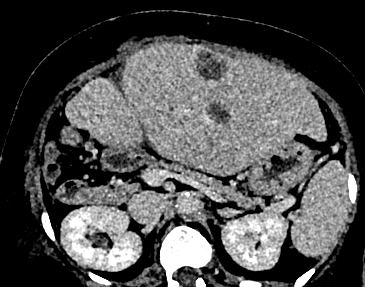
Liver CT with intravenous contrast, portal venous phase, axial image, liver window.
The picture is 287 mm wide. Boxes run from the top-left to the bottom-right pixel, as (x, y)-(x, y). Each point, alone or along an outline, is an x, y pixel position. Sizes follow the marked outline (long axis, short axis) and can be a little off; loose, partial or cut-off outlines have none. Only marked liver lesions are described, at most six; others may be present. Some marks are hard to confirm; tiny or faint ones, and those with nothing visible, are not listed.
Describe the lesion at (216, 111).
Hypoattenuating, poorly enhancing focal lesion in the liver, about 1.9 x 1.4 cm. It is hypoattenuating to the liver parenchyma by about 45 HU (35 versus 80 HU).
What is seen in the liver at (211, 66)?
Rounded poorly enhancing, hypoattenuating lesion in the liver, about 2.7 x 2.3 cm. Its attenuation is about 40 HU; the adjacent liver is about 80 HU.